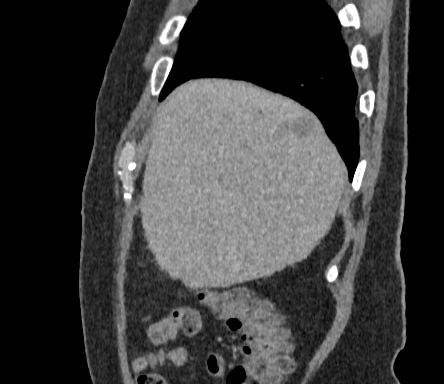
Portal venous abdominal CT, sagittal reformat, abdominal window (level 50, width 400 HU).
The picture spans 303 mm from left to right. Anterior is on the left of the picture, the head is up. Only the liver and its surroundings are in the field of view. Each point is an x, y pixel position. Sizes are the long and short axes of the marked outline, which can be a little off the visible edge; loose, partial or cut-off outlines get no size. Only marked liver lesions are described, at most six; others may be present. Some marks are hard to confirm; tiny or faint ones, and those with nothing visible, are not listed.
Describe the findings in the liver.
This plane shows a hypoattenuating, poorly enhancing lesion in the right lobe, posteriorly.
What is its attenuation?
Its attenuation is about 55 HU; the adjacent liver is about 90 HU.
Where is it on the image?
Position: (301, 126).